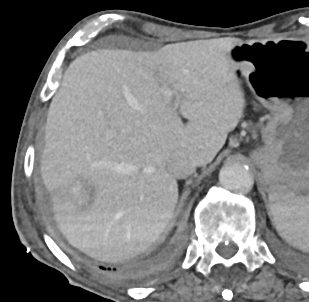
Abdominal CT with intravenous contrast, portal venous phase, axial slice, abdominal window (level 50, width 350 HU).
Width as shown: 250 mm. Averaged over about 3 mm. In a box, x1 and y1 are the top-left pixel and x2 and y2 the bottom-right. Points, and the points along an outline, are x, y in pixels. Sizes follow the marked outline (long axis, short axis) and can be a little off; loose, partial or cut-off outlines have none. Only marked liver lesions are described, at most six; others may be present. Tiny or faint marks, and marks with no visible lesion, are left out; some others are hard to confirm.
This slice shows a hypoattenuating lesion in the right liver lobe. It measures about 85 HU against about 105 HU in the liver around it. It enhances unevenly, from about 60 to 115 HU. Position: (84, 193).